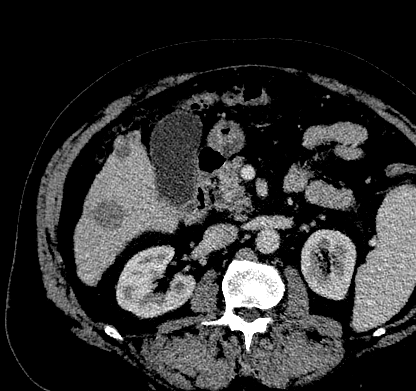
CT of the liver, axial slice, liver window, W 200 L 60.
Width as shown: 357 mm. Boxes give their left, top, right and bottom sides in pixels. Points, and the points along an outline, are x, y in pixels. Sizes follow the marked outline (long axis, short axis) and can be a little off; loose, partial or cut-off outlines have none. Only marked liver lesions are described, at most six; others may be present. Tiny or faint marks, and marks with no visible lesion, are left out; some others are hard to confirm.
This slice shows at least two marked liver lesions. (1) 30 x 25 mm hypoattenuating lesion in the right lobe, outline (102, 201) (114, 201) (122, 207) (124, 210) (124, 216) (120, 226) (114, 229) (104, 228) (97, 224) (90, 216) (89, 213) (90, 210) (97, 203). (2) 16 x 12 mm hypoattenuating lesion in the right hepatic lobe, outline (124, 143) (128, 143) (130, 152) (126, 157) (119, 158) (115, 154) (115, 151) (119, 145). Lesion 1 measures about 45 HU against about 75 HU in the liver around it.